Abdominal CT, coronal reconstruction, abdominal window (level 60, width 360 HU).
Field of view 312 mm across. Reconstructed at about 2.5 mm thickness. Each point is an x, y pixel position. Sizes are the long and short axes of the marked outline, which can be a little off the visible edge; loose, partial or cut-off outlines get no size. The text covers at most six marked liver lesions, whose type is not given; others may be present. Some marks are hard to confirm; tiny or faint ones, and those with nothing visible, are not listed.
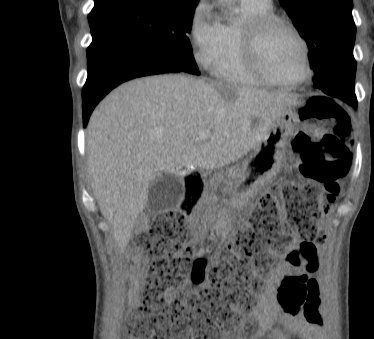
This plane shows two marked liver lesions. (1) 21 by 17 mm hypoattenuating lesion in the left liver lobe, at (228, 91). (2) 12 by 11 mm round hypoattenuating lesion in the left lobe, at (255, 121). Lesion 1 measures about 60 HU against about 95 HU in the liver around it.